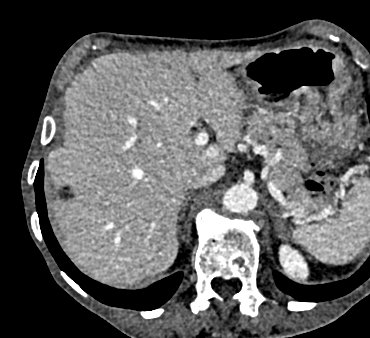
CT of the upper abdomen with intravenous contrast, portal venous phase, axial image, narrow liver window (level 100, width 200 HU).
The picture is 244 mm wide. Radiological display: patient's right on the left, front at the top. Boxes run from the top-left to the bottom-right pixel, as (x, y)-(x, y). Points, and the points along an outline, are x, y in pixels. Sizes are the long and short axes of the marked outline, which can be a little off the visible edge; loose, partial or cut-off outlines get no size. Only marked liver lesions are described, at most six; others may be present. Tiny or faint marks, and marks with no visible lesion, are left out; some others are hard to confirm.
{"findings": "There is a hypoattenuating, poorly enhancing lesion in the right lobe, measuring about 1.1 x 0.9 cm.", "appearance": "It is hypoattenuating to the liver parenchyma by about 75 HU (45 versus 120 HU). It is well defined.", "position": "Its outline runs through (63, 186) (68, 186) (73, 192) (73, 195) (68, 199) (62, 199) (57, 194) (58, 190).", "impression": "Hypoattenuating, poorly enhancing lesion in the right lobe, 1.1 cm on this slice."}